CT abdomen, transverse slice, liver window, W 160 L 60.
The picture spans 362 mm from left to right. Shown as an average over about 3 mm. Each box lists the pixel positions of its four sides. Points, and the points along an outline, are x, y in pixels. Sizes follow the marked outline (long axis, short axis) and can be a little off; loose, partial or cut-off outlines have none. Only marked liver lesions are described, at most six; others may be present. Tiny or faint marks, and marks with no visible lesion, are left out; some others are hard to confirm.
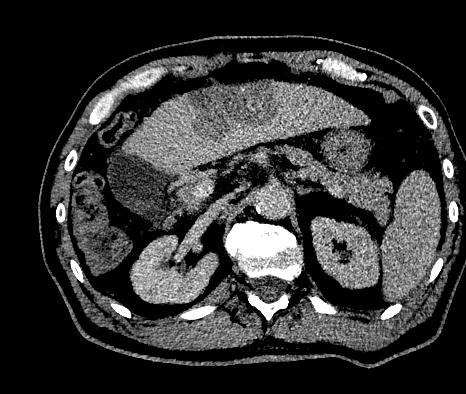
Description: A hypoattenuating lesion is seen mostly in the left hepatic lobe, subcapsular; it measures about 71 by 44 mm on this slice. It measures about 50 HU against about 75 HU in the liver around it. Its outline runs through (255, 80) (267, 80) (271, 82) (275, 89) (274, 99) (276, 103) (276, 113) (269, 121) (262, 124) (233, 122) (227, 133) (218, 141) (203, 138) (195, 132) (193, 128) (193, 122) (196, 117) (197, 111) (188, 101) (187, 96) (190, 92) (208, 88) (221, 83) (249, 82).
IMPRESSION: Hypoattenuating lesion, 7.1 cm, mostly in the left hepatic lobe.